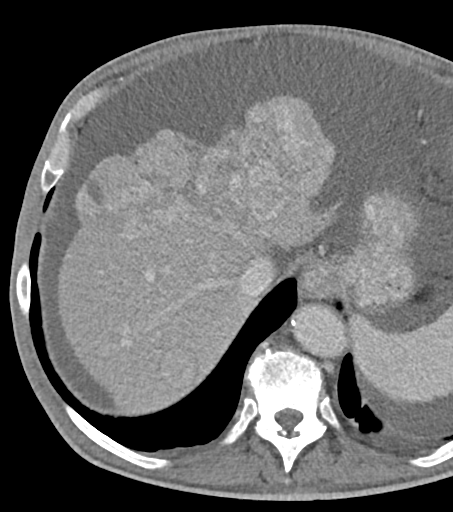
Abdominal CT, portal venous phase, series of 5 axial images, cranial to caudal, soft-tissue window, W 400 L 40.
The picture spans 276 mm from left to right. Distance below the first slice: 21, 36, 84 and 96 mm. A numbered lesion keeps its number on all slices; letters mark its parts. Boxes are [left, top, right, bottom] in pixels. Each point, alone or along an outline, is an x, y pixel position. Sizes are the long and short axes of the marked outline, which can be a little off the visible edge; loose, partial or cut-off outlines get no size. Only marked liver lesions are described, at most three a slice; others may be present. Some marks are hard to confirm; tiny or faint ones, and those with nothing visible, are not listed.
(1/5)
(1) There is a large lobulated heterogeneously enhancing lesion in the liver. Its values run from about 45 to 110 HU. It may consist of adjoining lesions. Position: (275, 159).
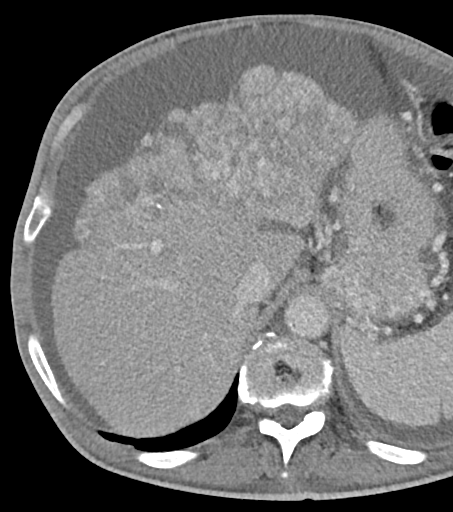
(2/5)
(1) This slice shows a large lobulated mass lesion with heterogeneous contrast enhancement mainly in the left lobe. Its values run from about 45 to 110 HU. It may consist of adjoining lesions. Location on the image: (281, 122).
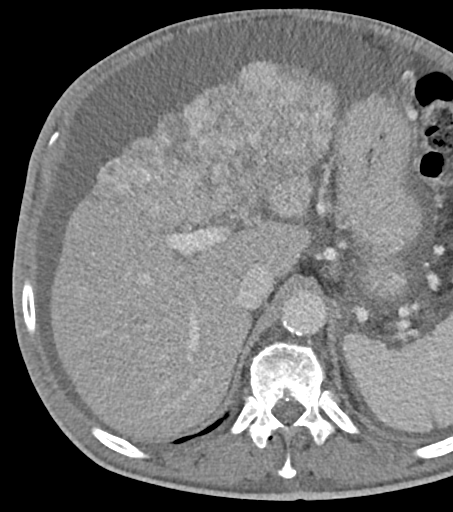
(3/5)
(1) This slice shows a large lesion with heterogeneous enhancement in the liver. Its values run from about 45 to 110 HU. It lies at (264, 138).
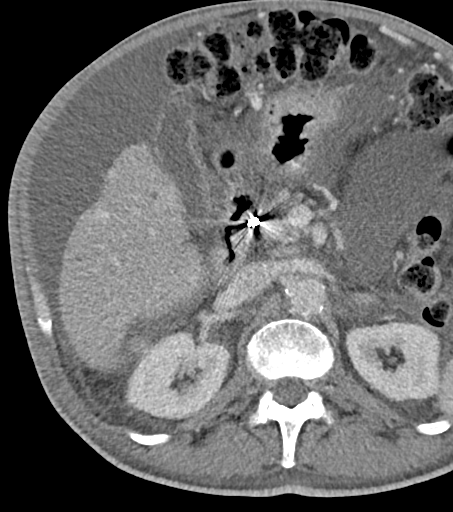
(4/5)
(2) A hyperattenuating lesion is seen in the right liver lobe; it measures about 8 x 6 mm on this slice. Its bounding box is [95, 210, 106, 219].
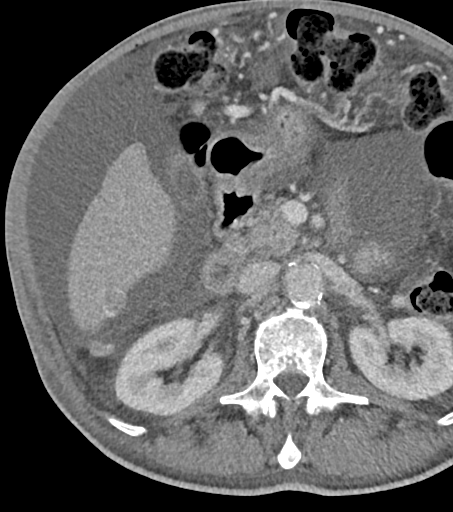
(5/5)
(3) This slice shows a faintly hypoattenuating focal lesion in the right lobe. It measures about 70 HU against about 80 HU in the liver around it. It lies at (112, 300).
IMPRESSION: These slices show three marked liver lesions in both lobes.